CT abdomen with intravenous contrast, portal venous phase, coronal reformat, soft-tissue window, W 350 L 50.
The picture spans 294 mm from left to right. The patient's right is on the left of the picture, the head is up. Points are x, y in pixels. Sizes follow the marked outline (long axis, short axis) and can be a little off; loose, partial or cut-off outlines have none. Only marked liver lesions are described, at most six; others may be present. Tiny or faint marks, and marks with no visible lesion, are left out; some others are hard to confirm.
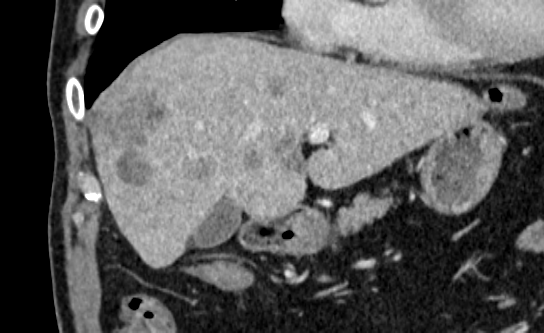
Findings: This plane shows five marked areas, which belong to four liver lesions. (1a) Hypoattenuating part in the right lobe, 54 x 41 mm overall, at (128, 121). (2) 20 x 14 mm oval hypoattenuating lesion in the left liver lobe, at (286, 153). (1b) Hypoattenuating part, in the right hepatic lobe, at (200, 170). (3) Round poorly enhancing, hypoattenuating lesion, 10 x 10 mm, in the liver, at (252, 161). (4) 9 mm hypoattenuating lesion in the left liver lobe, at (275, 87). Part 1a is hypoattenuating to the liver parenchyma by about 40 HU (60 versus 100 HU). It is partially enhancing, ranging from about 30 to 90 HU. It could be a cluster of lesions or two adjacent lesions that have merged.
Impression: Multiple liver lesions in both lobes, up to 5.4 cm here. All are hypoattenuating to the liver.